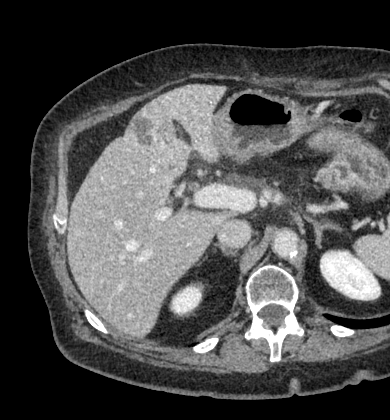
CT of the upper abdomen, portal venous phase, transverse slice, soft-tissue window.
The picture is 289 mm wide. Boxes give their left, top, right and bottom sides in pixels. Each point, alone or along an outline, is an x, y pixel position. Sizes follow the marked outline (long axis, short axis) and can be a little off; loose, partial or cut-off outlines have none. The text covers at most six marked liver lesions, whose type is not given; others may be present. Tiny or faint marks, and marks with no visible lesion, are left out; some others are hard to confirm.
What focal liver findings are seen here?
Ovoid hypoattenuating, poorly enhancing focal lesion in the right hepatic lobe, toward the front, about 22 by 15 mm.
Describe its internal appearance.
It measures about 50 HU against about 115 HU in the liver around it. Its margin is well defined.
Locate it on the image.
Position: left=132, top=118, right=152, bottom=144.